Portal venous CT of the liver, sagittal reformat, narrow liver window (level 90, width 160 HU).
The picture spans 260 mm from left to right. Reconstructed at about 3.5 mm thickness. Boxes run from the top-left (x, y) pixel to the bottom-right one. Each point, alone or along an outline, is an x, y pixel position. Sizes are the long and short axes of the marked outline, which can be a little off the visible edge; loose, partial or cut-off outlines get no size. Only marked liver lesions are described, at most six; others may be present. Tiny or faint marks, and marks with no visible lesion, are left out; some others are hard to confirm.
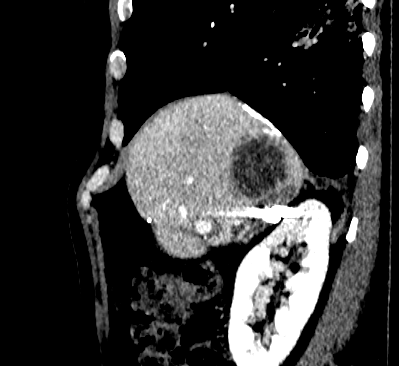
This plane shows a hypoattenuating lesion in the right lobe, posteriorly. It measures about 50 HU against about 115 HU in the liver around it. It enhances only in part, measuring from about 30 to 85 HU. Position: (258, 172).